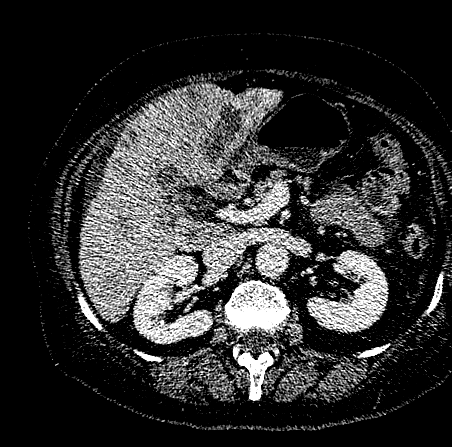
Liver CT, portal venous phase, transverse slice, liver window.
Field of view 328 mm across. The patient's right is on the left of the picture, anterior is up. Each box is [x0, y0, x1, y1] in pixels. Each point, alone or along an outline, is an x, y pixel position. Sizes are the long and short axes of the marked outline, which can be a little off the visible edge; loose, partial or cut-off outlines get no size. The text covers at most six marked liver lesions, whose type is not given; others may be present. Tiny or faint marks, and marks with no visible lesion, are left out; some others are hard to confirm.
This slice shows at least seven marked areas, which belong to at least five liver lesions. (1a) Hypoattenuating, poorly enhancing part, in the left hepatic lobe, at (231, 122). It is larger on the slices above. (2) Poorly enhancing, hypoattenuating lesion in the liver, at (170, 180). (1b) Faintly hypoattenuating part in the left lobe, at (201, 104). It is larger on the slices above. (1c) Mildly hypoattenuating part in the right liver lobe, anteriorly, at (116, 165). This slice passes near its lower end. (3) 1.3 x 1.1 cm hypoattenuating, poorly enhancing lesion in the liver, within [185, 226, 200, 243]. (4) Hypoattenuating lesion, 1.3 x 1.0 cm, in the right liver lobe, within [114, 216, 129, 232]. Part 1a is hypoattenuating to the liver parenchyma by about 45 HU (35 versus 80 HU).